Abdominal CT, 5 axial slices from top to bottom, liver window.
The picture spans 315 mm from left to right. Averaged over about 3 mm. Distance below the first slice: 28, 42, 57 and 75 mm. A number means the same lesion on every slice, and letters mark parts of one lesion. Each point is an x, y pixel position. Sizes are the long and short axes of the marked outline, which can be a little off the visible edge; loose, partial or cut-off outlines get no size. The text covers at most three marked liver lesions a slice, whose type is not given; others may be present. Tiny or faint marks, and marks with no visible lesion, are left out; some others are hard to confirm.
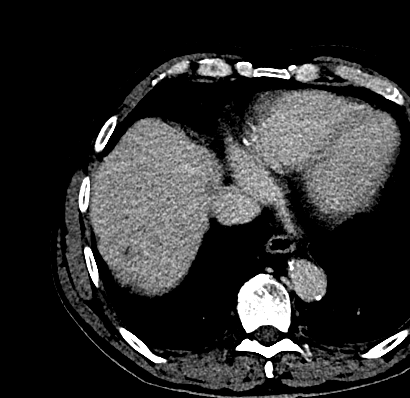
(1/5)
(1) Hypoattenuating focal lesion in the right hepatic lobe. Its attenuation is about 50 HU; the adjacent liver is about 85 HU. Location on the image: (127, 252).
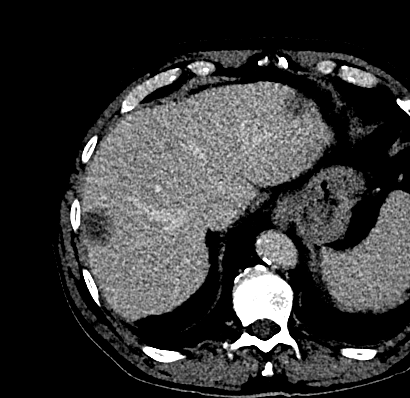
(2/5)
This slice shows two marked liver lesions. (2) 30 x 25 mm round hypoattenuating mass in the right liver lobe, at (97, 226). (3) Round hypoattenuating lesion, 18 x 15 mm, in the left lobe, at (294, 106). Lesion 2 is hypoattenuating to the liver parenchyma by about 45 HU (40 versus 85 HU).
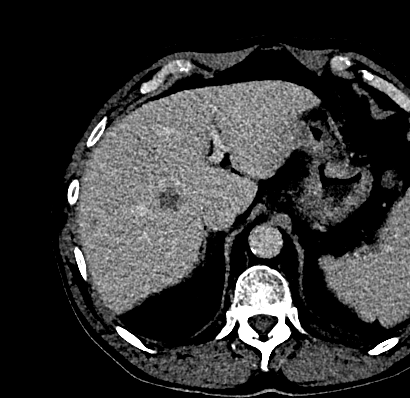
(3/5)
(4) Rounded hypoattenuating focal lesion in the right liver lobe, about 19 x 17 mm. Its attenuation is about 50 HU; the adjacent liver is about 90 HU.
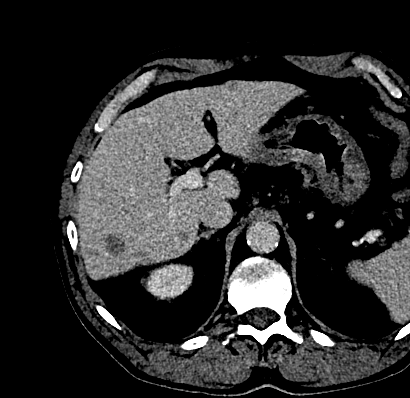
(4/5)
Two marked liver lesions are seen on this slice. (5) Hypoattenuating focal lesion, 18 x 14 mm, in the right hepatic lobe, at (115, 245). (6) 7 mm hypoattenuating focal lesion in the right liver lobe, at (183, 236). At this size, lesion 6 is too small to characterize. Lesion 5's attenuation is about 55 HU; the adjacent liver is about 85 HU.
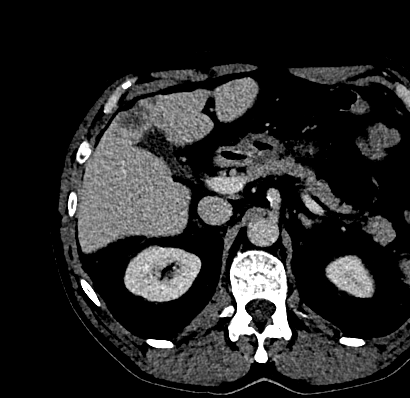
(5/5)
(7) This slice shows an oval hypoattenuating lesion mainly in the right lobe, abutting the liver capsule, about 26 x 16 mm. Its attenuation is about 50 HU; the adjacent liver is about 80 HU.
Impression: Seven marked liver lesions are seen on these slices in both lobes. The largest has a longest axial diameter of 30 mm over all slices, spans 31 mm from top to bottom and holds about 11 mL.